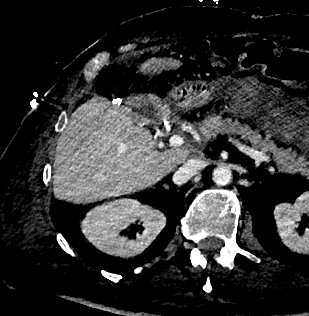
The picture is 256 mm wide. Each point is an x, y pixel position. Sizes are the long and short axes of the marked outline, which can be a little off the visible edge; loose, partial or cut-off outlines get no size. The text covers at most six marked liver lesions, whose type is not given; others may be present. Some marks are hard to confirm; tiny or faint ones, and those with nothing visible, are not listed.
CT of the liver, portal venous phase, axial image, liver window.
No focal liver lesion is marked on this slice.